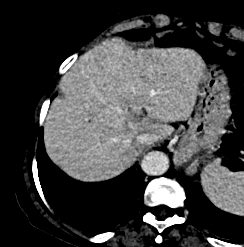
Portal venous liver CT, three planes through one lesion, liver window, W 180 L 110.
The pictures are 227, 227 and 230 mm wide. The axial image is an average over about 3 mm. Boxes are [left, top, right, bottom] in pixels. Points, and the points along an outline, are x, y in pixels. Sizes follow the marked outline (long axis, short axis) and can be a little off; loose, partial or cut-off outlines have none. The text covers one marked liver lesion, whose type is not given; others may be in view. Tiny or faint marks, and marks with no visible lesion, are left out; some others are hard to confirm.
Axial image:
This slice shows a hypoattenuating lesion in the liver. It is hypoattenuating to the liver parenchyma by about 25 HU (90 versus 115 HU). Location on the image: (138, 117).
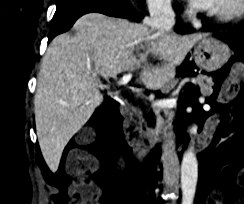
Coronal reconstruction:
20 by 13 mm. Its outline runs through 144,41 148,43 147,51 139,59 133,57 131,55 131,48 134,45.
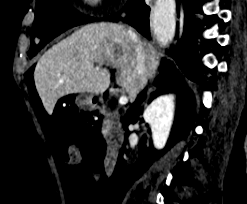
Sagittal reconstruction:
16 by 13 mm. Its outline runs through 114,43 118,43 123,47 123,54 116,59 111,54 110,48 111,45.
Impression: Hypoattenuating lesion in the liver.